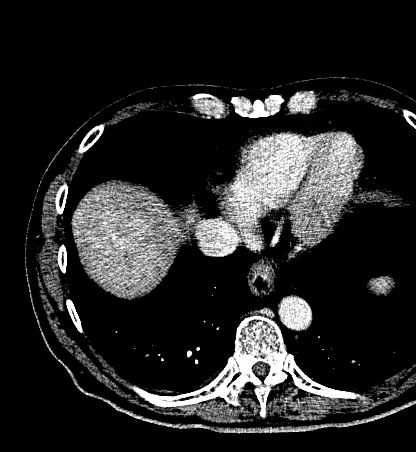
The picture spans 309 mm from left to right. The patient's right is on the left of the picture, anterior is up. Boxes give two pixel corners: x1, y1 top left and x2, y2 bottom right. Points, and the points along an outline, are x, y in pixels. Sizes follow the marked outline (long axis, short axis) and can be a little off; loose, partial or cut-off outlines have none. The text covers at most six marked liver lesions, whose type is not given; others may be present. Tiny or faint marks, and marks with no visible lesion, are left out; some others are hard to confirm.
CT of the upper abdomen, portal venous phase, axial slice, narrow liver window (level 70, width 150 HU).
On this image: This slice shows a mildly hypoattenuating focal lesion mostly in the right hepatic lobe. This slice passes near its upper end. It is hypoattenuating to the liver parenchyma by about 15 HU (65 versus 80 HU). Location on the image: (142, 208).
Conclusion: Mildly hypoattenuating focal lesion mostly in the right hepatic lobe.